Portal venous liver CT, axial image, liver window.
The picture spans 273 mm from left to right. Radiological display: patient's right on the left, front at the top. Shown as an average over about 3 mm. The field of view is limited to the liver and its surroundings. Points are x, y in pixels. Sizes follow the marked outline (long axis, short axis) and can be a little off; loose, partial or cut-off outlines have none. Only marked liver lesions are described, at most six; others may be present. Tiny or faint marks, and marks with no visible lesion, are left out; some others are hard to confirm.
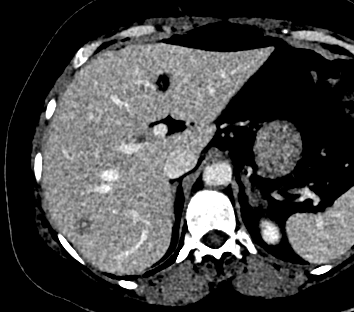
A rounded hypoattenuating lesion is seen in the right liver lobe, posteriorly; it measures about 14 x 13 mm on this slice. Its attenuation is about 75 HU; the adjacent liver is about 100 HU. It lies at (82, 225).